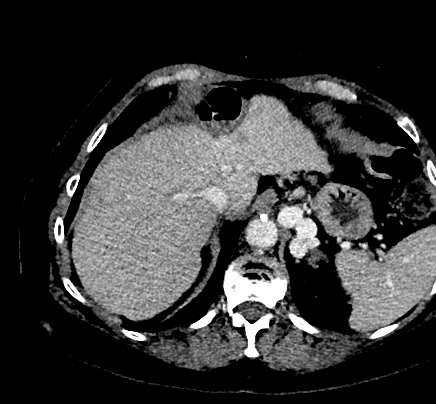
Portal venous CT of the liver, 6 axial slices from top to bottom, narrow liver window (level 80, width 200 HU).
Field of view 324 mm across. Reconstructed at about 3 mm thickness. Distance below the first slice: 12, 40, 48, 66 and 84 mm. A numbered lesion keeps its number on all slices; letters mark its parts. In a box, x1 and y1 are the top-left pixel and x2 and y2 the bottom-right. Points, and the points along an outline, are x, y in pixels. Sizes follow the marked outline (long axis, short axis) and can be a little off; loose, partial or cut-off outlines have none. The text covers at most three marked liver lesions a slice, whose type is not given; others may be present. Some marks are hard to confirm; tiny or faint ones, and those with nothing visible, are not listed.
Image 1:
(1) A rounded hypoattenuating lesion is seen in the left hepatic lobe; it measures about 10 by 8 mm on this slice. Its attenuation is about 85 HU; the adjacent liver is about 110 HU. Position: x1=237 y1=132 x2=247 y2=143.
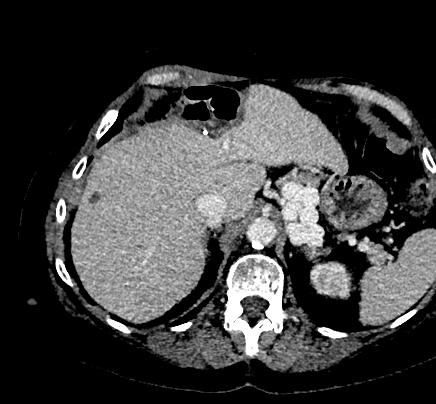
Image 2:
(2) A hypoattenuating lesion is seen in the right lobe; it measures about 9 mm on this slice. At this size it is too small to characterize. Location on the image: x1=88 y1=193 x2=100 y2=203.
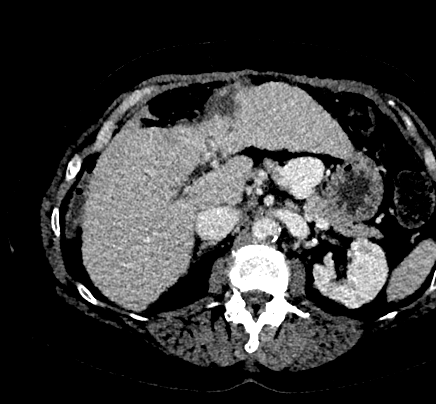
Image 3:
(3) There is a round poorly enhancing, hypoattenuating focal lesion in the left liver lobe, measuring about 23 by 21 mm. Its attenuation is about 40 HU; the adjacent liver is about 105 HU. Its bounding box is x1=209 y1=91 x2=239 y2=119.
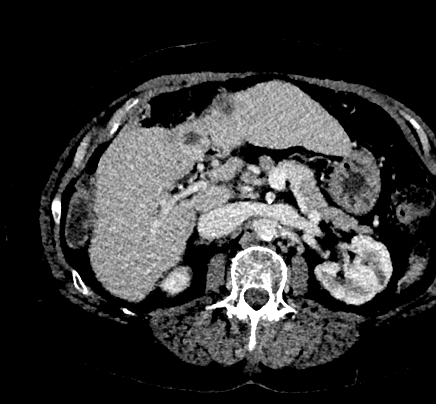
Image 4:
Two focal liver lesions are marked on this slice. (3) 16 by 13 mm poorly enhancing, hypoattenuating lesion in the left liver lobe, within x1=216 y1=97 x2=234 y2=115. (4) 13 by 11 mm rounded hypoattenuating, poorly enhancing lesion in the liver, within x1=183 y1=130 x2=200 y2=144. Lesion 3 measures about 55 HU against about 105 HU in the liver around it.
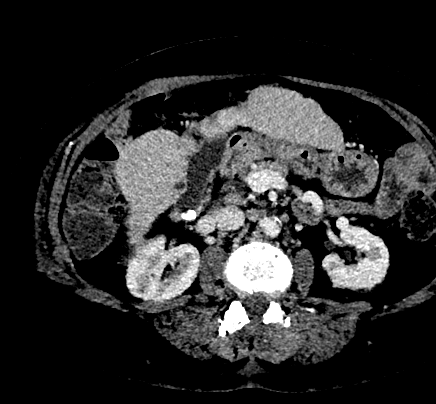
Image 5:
(5) Hypoattenuating focal lesion in the liver, about 7 mm. At this size it is too small to characterize. It lies within x1=175 y1=182 x2=184 y2=189.
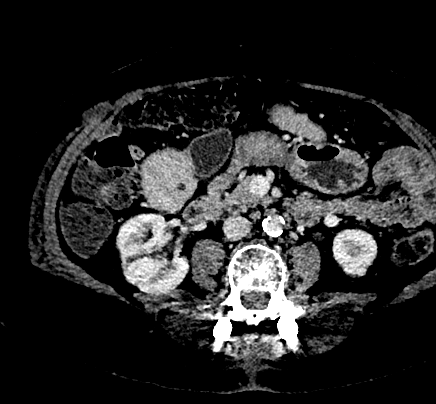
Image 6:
(6) There is a hypoattenuating lesion in the liver, measuring about 6 mm. At this size it is too small to characterize. Position: x1=178 y1=184 x2=184 y2=189.
Summary: The scan holds six marked liver lesions in both lobes. The largest spans 24 mm transverse, 22 mm anteroposterior and 22 mm craniocaudal, volume about 5.3 mL. Total marked lesion volume is about 7.6 mL.